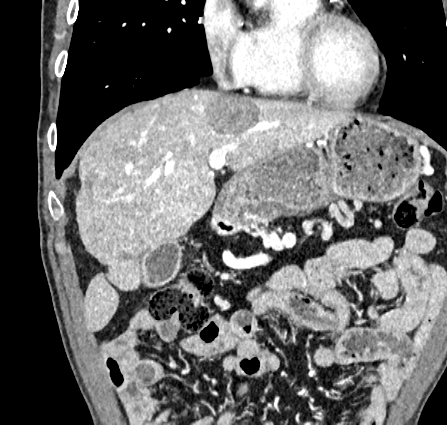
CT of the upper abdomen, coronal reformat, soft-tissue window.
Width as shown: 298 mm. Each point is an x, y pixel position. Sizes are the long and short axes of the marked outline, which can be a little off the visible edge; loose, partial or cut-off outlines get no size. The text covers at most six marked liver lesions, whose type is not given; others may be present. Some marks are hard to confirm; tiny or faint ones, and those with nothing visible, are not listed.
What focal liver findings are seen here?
This plane shows two marked liver lesions. (1) 36 by 28 mm hypoattenuating mass lesion in the left lobe, at (228, 114). (2) Hypoattenuating lesion in the right hepatic lobe, at (125, 256). Only its margin lies in this plane.
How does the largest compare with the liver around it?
Lesion 1's attenuation is about 95 HU; the adjacent liver is about 150 HU.